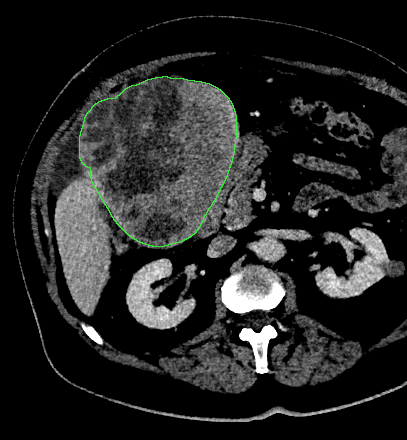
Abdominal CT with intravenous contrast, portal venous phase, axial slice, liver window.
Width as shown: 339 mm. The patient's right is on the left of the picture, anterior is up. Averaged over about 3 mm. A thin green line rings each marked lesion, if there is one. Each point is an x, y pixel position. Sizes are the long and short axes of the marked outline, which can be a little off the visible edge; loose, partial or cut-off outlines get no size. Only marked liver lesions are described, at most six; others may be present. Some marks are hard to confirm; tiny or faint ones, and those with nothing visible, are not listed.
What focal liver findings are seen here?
Hypoattenuating lesion in the liver, abutting the liver capsule, about 143 x 127 mm.
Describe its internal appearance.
It is hypoattenuating to the liver parenchyma by about 50 HU (50 versus 100 HU). It is partially enhancing, ranging from about 15 to 85 HU.